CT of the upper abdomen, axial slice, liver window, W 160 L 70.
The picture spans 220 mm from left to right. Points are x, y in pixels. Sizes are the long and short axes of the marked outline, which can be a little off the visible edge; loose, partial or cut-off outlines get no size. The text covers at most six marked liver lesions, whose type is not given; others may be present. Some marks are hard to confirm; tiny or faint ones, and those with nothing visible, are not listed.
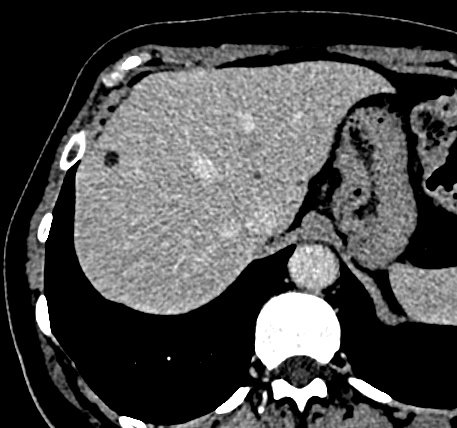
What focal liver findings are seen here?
This slice shows a hypoattenuating lesion in the right hepatic lobe, about 0.8 cm. At this size it is too small to characterize.
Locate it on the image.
Location on the image: (111, 158).